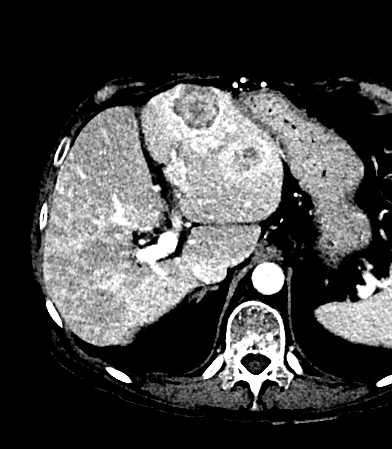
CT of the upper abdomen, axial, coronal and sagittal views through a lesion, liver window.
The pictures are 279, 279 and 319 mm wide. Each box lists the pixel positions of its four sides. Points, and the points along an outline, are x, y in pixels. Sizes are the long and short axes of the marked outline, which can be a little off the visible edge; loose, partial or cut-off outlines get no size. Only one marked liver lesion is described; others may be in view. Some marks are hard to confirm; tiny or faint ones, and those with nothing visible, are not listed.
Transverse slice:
There is a hypoattenuating lesion in the left hepatic lobe, measuring about 36 x 32 mm. Its attenuation is about 120 HU; the adjacent liver is about 150 HU. It is heterogeneous, ranging from about 90 to 145 HU. Position: left=172, top=86, right=219, bottom=128.
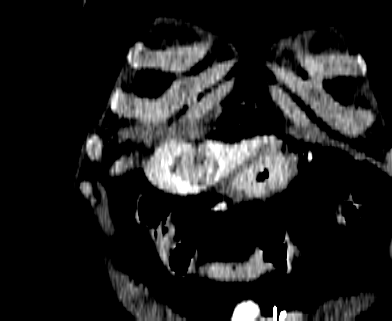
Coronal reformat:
34 x 34 mm. Position: left=171, top=143, right=218, bottom=189.
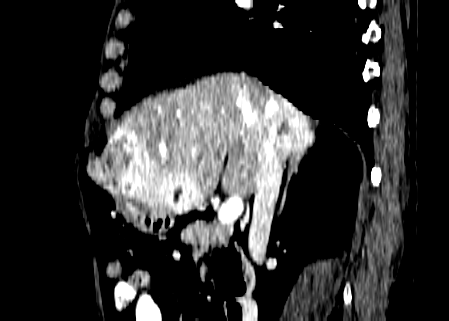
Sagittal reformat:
37 x 28 mm. Its bounding box is left=87, top=139, right=129, bottom=189.
IMPRESSION: The lesion is 3.5 x 3.2 x 3.6 cm in extent (transverse x anteroposterior x craniocaudal), about 17 mL.